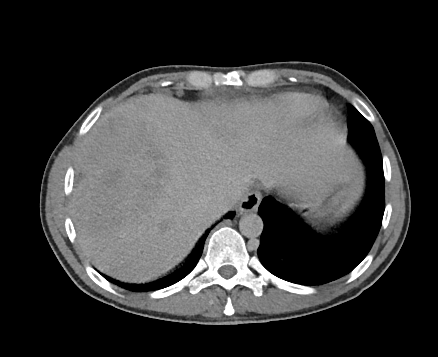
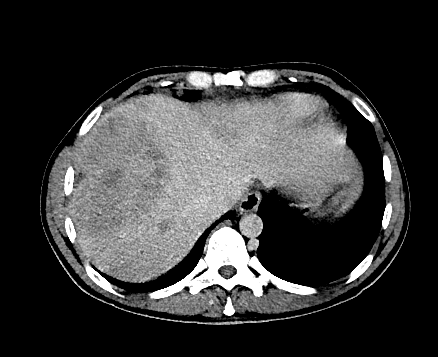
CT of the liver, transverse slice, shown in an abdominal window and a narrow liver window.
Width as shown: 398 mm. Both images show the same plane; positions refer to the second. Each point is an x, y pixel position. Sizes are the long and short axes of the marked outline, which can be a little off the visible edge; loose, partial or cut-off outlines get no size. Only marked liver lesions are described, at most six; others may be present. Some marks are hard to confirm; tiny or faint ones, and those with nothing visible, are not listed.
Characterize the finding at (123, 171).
Ovoid faintly hypoattenuating lesion mostly in the right hepatic lobe, about 11.3 x 8.1 cm. Its attenuation is about 65 HU; the adjacent liver is about 80 HU.
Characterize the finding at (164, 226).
Hypoattenuating lesion in the right liver lobe.